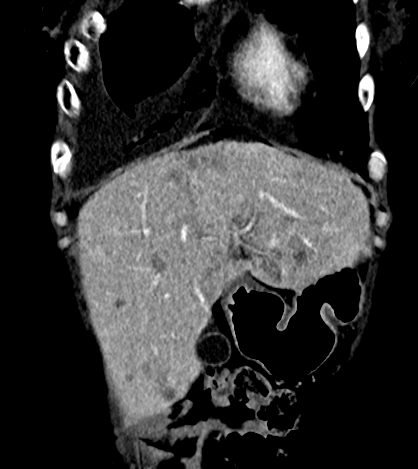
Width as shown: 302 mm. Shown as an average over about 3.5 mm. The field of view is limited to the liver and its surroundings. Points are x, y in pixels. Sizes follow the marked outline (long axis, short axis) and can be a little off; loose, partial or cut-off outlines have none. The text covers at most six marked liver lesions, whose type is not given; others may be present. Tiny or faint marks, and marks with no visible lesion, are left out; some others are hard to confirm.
CT of the upper abdomen, portal venous phase, coronal reformatted image, narrow liver window (level 90, width 160 HU).
This plane shows at least seven marked liver lesions. (1) Ovoid hypoattenuating lesion, 17 by 12 mm, in the left hepatic lobe, at (272, 271). (2) 12 by 10 mm hypoattenuating, poorly enhancing lesion in the left liver lobe, at (301, 256). (3) 12 by 10 mm hypoattenuating lesion in the liver, at (169, 394). (4) 11 by 8 mm hypoattenuating lesion in the liver, at (156, 263). (5) Hypoattenuating focal lesion in the left hepatic lobe, at (173, 175). (6) Hypoattenuating lesion, 7 by 5 mm, in the liver, at (119, 303). Lesion 1's attenuation is about 75 HU; the adjacent liver is about 95 HU.